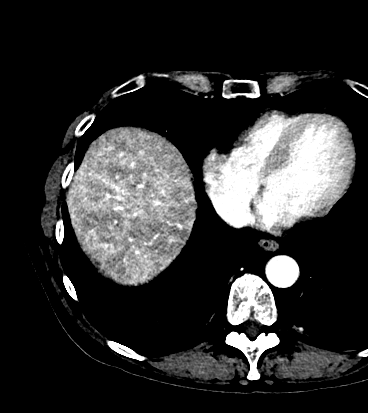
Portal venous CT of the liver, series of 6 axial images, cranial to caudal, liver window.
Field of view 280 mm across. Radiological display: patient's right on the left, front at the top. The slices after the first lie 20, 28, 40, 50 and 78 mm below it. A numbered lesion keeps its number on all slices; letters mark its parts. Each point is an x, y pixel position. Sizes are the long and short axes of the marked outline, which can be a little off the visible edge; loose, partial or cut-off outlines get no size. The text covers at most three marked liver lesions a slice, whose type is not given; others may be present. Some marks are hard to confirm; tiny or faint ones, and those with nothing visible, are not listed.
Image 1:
(1) A hypoattenuating lesion is seen in the right liver lobe. It is hypoattenuating to the liver parenchyma by about 20 HU (105 versus 125 HU). Location on the image: (91, 219).
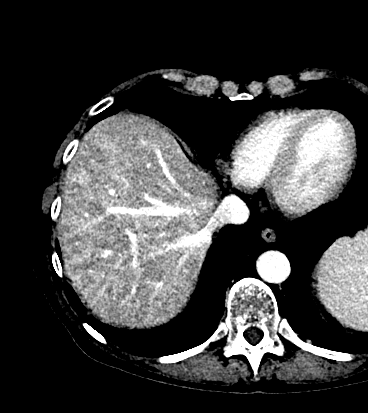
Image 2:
(2) There is an ovoid hypoattenuating focal lesion in the right hepatic lobe, measuring about 15 x 11 mm. It is hypoattenuating to the liver parenchyma by about 20 HU (105 versus 125 HU). It lies at (93, 209).
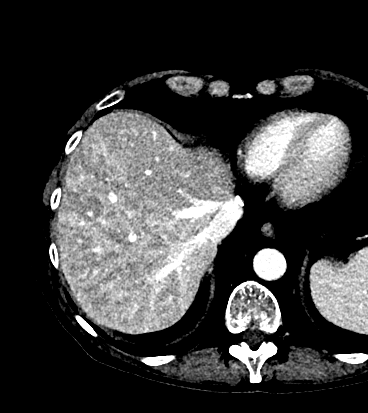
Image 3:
(2) Hypoattenuating lesion in the right hepatic lobe. Its attenuation is about 105 HU; the adjacent liver is about 125 HU. It lies at (89, 207).
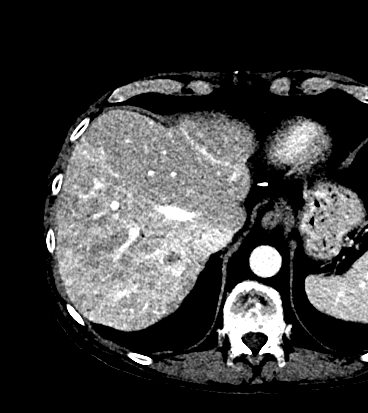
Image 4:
(3) This slice shows a hypoattenuating lesion in the right liver lobe, about 12 x 8 mm. Its margin is well defined. It lies at (172, 257).
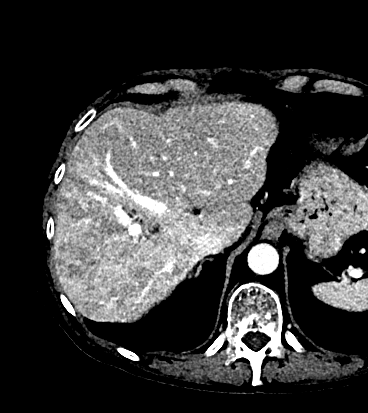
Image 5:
(4) This slice shows a hypoattenuating focal lesion in the right hepatic lobe, toward the back. It lies at (73, 270).
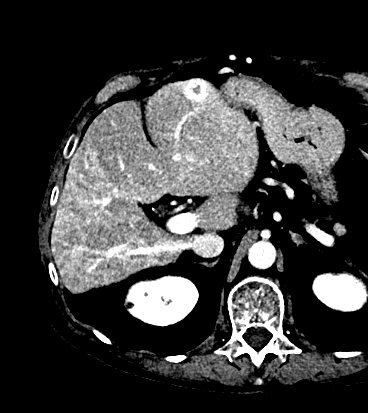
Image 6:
(5) There is a rounded hyperattenuating focal lesion in the left lobe, subcapsular, measuring about 16 x 15 mm. Its attenuation is about 180 HU; the adjacent liver is about 130 HU.
Conclusion: These slices show five marked liver lesions in both lobes.